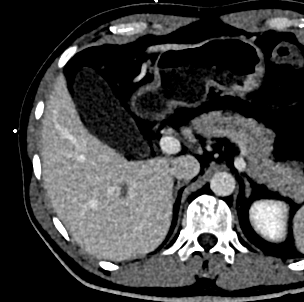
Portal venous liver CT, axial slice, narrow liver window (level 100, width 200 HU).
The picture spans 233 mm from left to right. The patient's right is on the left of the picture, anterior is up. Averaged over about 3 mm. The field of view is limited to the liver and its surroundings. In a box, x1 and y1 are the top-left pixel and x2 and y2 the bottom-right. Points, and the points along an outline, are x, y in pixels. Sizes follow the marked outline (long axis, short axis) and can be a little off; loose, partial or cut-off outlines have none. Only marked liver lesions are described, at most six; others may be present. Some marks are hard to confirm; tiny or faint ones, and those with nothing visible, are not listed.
A hypoattenuating lesion is seen in the right hepatic lobe; it measures about 10 x 6 mm on this slice. It is hypoattenuating to the liver parenchyma by about 55 HU (65 versus 120 HU). Position: x1=120 y1=184 x2=127 y2=196.